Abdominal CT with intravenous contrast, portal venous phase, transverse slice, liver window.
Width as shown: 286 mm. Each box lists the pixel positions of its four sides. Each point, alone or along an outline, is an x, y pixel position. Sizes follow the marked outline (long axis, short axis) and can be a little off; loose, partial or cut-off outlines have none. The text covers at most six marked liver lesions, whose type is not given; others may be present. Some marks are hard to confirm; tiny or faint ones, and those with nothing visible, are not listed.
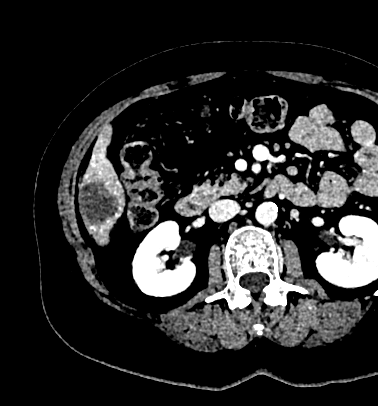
- Findings: This slice shows a poorly enhancing, hypoattenuating mass lesion in the right lobe, abutting the liver capsule, about 3.6 x 2.8 cm.
- Appearance: It is hypoattenuating to the liver parenchyma by about 60 HU (35 versus 95 HU).
- Position: left=80, top=182, right=117, bottom=227.
- Impression: Poorly enhancing, hypoattenuating mass lesion, 3.6 cm, in the right lobe.